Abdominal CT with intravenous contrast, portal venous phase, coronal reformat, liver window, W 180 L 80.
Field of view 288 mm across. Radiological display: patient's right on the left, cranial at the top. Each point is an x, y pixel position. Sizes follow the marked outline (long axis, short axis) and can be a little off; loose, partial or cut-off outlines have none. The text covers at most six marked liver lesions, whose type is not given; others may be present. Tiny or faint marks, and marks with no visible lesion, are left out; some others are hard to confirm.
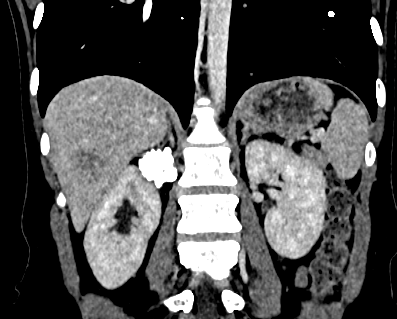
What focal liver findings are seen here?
Hypoattenuating lesion in the right liver lobe.
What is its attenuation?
It is hypoattenuating to the liver parenchyma by about 20 HU (75 versus 95 HU).
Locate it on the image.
Location on the image: (88, 166).